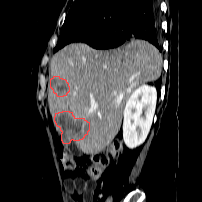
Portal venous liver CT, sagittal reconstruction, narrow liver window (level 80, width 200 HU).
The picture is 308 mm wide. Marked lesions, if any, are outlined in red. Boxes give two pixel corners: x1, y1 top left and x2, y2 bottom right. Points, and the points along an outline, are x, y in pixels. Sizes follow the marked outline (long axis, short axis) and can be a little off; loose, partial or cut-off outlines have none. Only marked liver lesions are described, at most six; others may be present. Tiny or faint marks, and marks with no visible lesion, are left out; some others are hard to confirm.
Description: Two focal liver lesions are marked on this plane. (1) 5.4 x 4.0 cm hypoattenuating mass mainly in the right lobe, at (72, 128). (2) 3.1 x 2.3 cm oval mildly hypoattenuating lesion in the liver, at (60, 86). Lesion 1's attenuation is about 65 HU; the adjacent liver is about 90 HU.
Impression: Two liver lesions, the largest 5.4 cm on this plane.